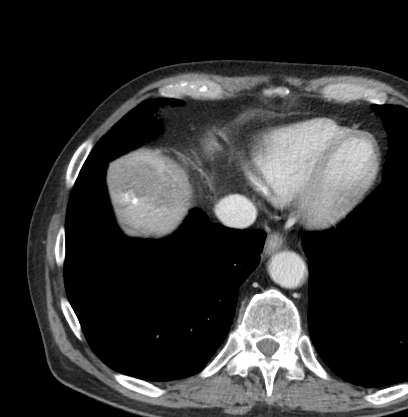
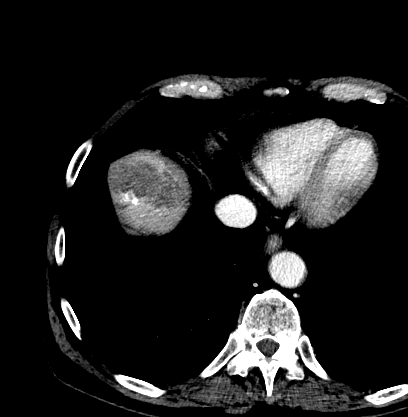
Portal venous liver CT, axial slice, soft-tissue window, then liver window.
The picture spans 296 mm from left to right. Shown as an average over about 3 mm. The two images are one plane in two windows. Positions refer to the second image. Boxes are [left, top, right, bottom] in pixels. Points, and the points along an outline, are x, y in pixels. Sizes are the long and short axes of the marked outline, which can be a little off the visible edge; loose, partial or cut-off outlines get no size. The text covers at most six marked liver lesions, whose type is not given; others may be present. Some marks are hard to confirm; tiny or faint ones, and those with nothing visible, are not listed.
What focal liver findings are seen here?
There is a hypoattenuating lesion mainly in the right lobe, measuring about 54 by 24 mm.
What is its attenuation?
It measures about 70 HU against about 95 HU in the liver around it.
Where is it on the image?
Outline: 140,164 148,164 170,178 183,182 186,186 186,192 184,196 172,205 159,205 147,197 137,196 130,191 123,190 114,185 113,183 116,179.